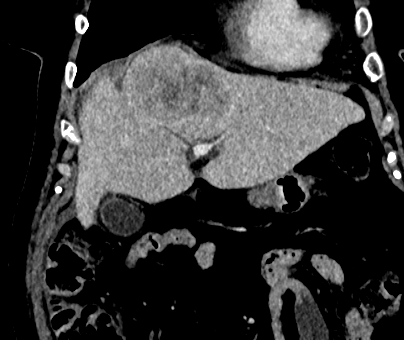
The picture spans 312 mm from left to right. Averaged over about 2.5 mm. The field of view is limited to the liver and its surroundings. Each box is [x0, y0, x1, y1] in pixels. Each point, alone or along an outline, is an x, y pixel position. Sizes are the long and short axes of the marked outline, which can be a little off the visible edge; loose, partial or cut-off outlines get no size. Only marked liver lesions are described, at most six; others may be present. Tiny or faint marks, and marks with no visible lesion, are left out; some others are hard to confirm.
Liver CT, coronal reconstruction, liver window, W 180 L 70.
Findings: Large hypoattenuating mass mainly in the left lobe. It is hypoattenuating to the liver parenchyma by about 20 HU (65 versus 85 HU). It lies at (168, 89).
Conclusion: Large hypoattenuating mass mainly in the left lobe on this plane.